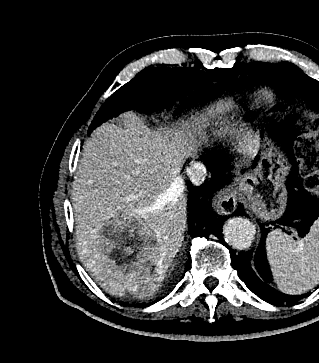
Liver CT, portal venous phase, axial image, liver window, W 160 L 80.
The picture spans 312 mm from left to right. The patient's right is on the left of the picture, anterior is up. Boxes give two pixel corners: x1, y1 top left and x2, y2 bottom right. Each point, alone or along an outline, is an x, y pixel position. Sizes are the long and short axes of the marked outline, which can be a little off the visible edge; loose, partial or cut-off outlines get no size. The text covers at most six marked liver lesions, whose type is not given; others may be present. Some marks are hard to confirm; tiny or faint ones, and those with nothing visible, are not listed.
- Findings: This slice shows a large hypoattenuating lesion in the right liver lobe.
- Appearance: It is hypoattenuating to the liver parenchyma by about 30 HU (70 versus 100 HU).
- Position: (124, 240).
- Impression: Large hypoattenuating lesion in the right liver lobe.